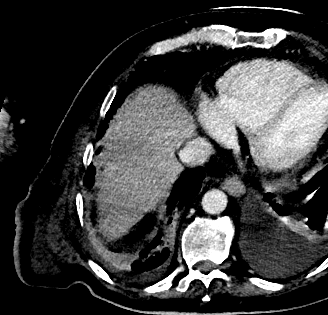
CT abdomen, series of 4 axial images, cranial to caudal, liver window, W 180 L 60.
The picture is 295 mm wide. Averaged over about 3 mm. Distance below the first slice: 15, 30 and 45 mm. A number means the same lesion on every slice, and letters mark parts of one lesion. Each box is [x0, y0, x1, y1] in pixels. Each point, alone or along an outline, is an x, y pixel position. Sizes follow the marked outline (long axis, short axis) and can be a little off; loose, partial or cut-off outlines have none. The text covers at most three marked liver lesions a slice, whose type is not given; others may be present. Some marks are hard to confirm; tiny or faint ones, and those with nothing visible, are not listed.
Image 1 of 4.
No focal liver lesion is marked on this slice.
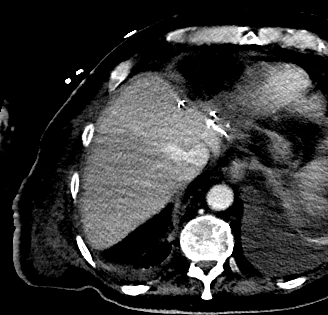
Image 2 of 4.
No liver lesion is outlined on this slice.
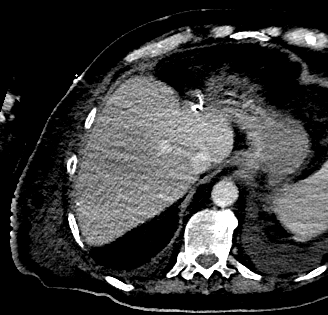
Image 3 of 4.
No marked lesion here.
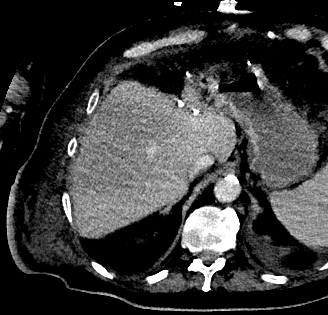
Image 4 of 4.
No marked lesion here.
IMPRESSION: No focal liver lesion is marked in this scan.